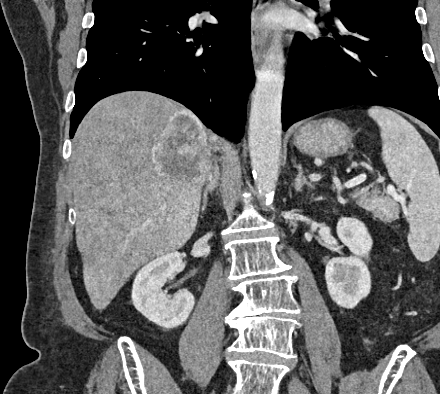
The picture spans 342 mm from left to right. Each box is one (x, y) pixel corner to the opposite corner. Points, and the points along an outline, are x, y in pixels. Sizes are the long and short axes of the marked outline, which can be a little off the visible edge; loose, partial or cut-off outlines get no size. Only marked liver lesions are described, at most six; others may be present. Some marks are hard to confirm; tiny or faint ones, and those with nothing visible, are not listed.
CT of the upper abdomen with intravenous contrast, portal venous phase, coronal reformatted image, soft-tissue window, W 400 L 40.
{"findings": "This plane shows two marked liver lesions. (1) Hypoattenuating mass, mostly in the right hepatic lobe, at (180, 158). This plane passes near its edge. (2) 1.1 x 0.9 cm hypoattenuating lesion in the right hepatic lobe, within (85, 254) to (96, 266).", "appearance": "Lesion 1 measures about 55 HU against about 80 HU in the liver around it. It is partially enhancing, ranging from about 25 to 105 HU.", "impression": "Two liver lesions in the right lobe on this plane."}